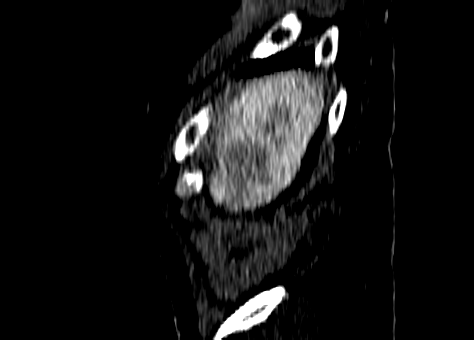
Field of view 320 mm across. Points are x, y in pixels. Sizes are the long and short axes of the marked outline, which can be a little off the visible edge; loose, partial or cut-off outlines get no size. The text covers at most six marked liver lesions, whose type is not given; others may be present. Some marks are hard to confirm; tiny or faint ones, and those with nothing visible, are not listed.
CT abdomen with intravenous contrast, portal venous phase, sagittal reformat, narrow liver window (level 110, width 160 HU).
{"findings": "Three focal liver lesions are marked on this plane. (1) Hypoattenuating lesion, in the right lobe, at (247, 162). This plane passes near its edge. (2) Hypoattenuating lesion, in the right liver lobe, at (280, 114). (3) Hypoattenuating focal lesion in the right liver lobe, at (268, 128).", "impression": "Multiple liver lesions in the right lobe. All are hypoattenuating to the liver."}